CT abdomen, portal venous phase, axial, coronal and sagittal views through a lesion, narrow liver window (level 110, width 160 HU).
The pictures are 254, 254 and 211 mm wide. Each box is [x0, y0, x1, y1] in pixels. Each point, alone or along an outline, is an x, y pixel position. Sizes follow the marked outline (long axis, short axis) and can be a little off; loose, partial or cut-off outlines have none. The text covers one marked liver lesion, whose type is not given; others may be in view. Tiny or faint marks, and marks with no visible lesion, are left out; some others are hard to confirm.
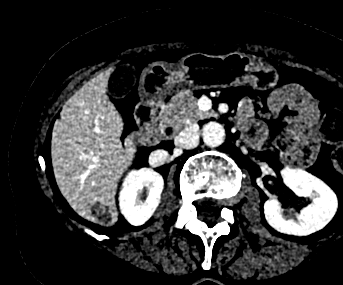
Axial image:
A hypoattenuating focal lesion is seen in the right hepatic lobe, posteriorly; it measures about 18 by 14 mm on this slice. It is hypoattenuating to the liver parenchyma by about 55 HU (70 versus 125 HU). Its edge follows 96,203 100,203 109,208 111,218 108,222 100,222 91,215 91,207.
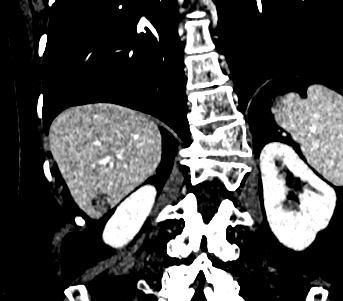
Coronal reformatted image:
15 by 14 mm. Outline: 97,193 105,193 110,199 110,206 105,210 96,210 91,206 91,200.
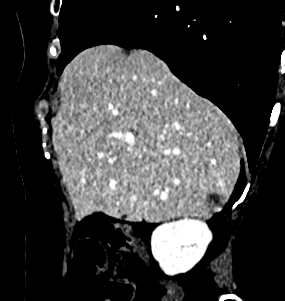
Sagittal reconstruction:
16 by 12 mm. Outline: 210,193 218,193 223,197 221,206 216,208 215,210 208,210 204,206 205,200.
Impression: The lesion has a longest axial diameter of 18 mm over all slices, spans 13 mm from top to bottom and holds about 1.6 mL.